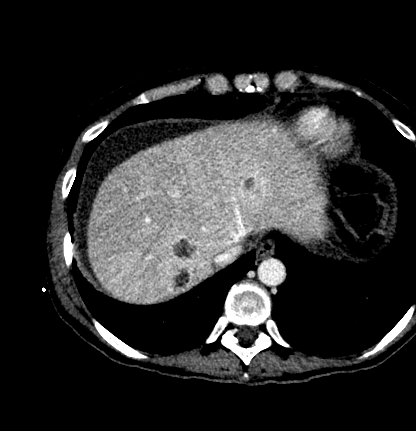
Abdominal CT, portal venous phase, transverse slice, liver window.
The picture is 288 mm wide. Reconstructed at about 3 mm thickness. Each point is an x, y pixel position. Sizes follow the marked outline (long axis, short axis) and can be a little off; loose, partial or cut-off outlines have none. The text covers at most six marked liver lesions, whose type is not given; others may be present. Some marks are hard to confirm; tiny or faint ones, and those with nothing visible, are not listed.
Three marked liver lesions are seen on this slice. (1) Hypoattenuating focal lesion, 14 x 12 mm, in the right hepatic lobe, at (183, 249). (2) 13 x 10 mm ovoid poorly enhancing, hypoattenuating lesion in the right liver lobe, posteriorly, at (181, 280). (3) Hypoattenuating lesion in the left hepatic lobe, at (249, 182). This slice passes near its lower end. Lesion 1 measures about 60 HU against about 130 HU in the liver around it.